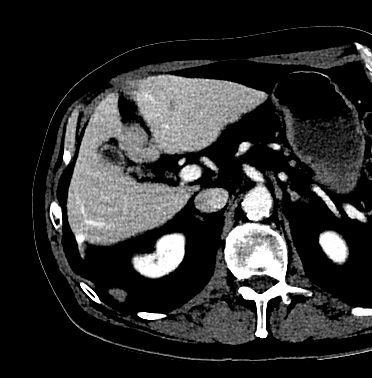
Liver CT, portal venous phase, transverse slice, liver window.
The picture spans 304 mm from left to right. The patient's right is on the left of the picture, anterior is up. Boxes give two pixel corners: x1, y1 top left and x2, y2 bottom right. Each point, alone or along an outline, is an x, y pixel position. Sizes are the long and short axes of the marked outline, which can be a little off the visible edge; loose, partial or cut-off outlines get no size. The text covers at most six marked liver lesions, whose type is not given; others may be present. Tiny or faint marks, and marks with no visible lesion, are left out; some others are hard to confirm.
Findings: There is a hypoattenuating lesion in the liver, measuring about 6 mm. At this size it is too small to characterize. Its outline runs through 170,102 173,102 174,104 173,108 169,108.
Impression: Hypoattenuating lesion, 6 mm, in the liver.